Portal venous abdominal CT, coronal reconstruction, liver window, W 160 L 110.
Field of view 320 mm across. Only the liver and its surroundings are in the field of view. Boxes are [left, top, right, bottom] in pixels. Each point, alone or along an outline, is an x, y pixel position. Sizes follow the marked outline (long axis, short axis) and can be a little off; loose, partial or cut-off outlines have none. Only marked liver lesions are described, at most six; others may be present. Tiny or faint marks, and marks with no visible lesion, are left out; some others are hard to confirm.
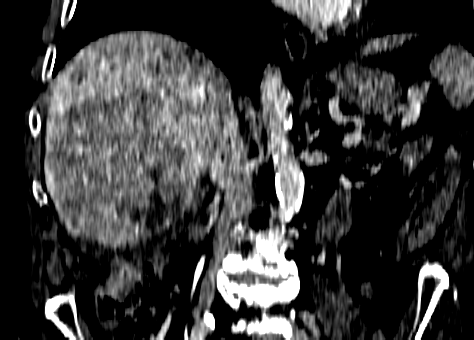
Description: This plane shows two marked areas that join into one lesion outside it. (1a) Large hypoattenuating part, in the right liver lobe, at (118, 185). (1b) Hypoattenuating part, in the right lobe, at (78, 77). Part 1a measures about 95 HU against about 120 HU in the liver around it. It is partially enhancing, ranging from about 35 to 120 HU.